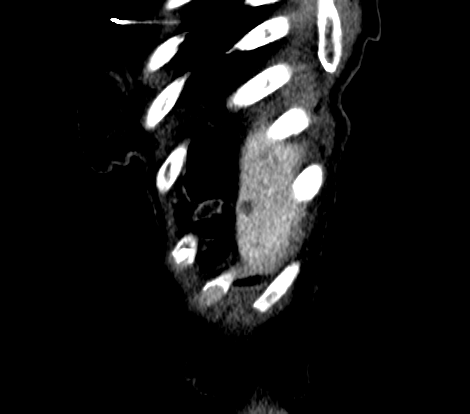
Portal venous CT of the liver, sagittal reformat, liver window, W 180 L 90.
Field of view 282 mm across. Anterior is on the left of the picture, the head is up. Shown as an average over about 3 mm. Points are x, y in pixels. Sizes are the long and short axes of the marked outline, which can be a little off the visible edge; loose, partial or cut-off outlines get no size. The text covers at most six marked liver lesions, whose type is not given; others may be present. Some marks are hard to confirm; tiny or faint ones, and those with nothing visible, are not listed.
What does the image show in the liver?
This plane shows a hypoattenuating lesion in the right hepatic lobe, about 0.9 cm. At this size it is too small to characterize.
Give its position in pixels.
Position: (247, 207).